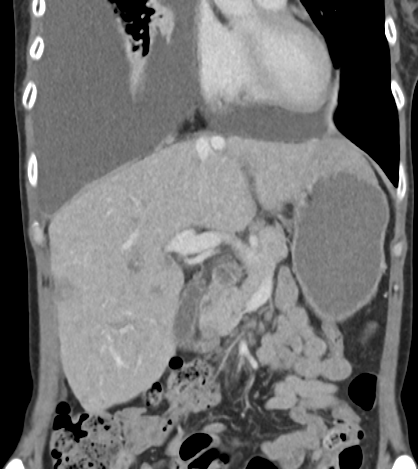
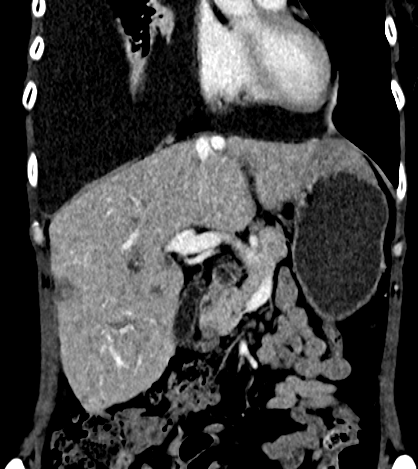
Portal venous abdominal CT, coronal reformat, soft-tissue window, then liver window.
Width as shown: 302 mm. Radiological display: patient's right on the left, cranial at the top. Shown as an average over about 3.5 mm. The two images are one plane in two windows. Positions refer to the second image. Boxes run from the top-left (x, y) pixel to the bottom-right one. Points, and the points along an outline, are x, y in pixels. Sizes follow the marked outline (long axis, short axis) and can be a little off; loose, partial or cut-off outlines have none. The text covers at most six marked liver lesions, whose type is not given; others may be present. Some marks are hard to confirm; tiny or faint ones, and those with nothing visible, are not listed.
{"findings": "Three marked liver lesions are seen on this plane. (1) Hypoattenuating lesion, 18 by 16 mm, in the right lobe, outline 57,278 66,278 74,286 75,288 70,298 64,299 63,301 59,301 55,298 54,284. (2) 13 by 11 mm round hypoattenuating focal lesion in the liver, outline 135,255 139,256 142,260 141,267 138,272 133,272 127,266 128,260. (3) Hypoattenuating lesion, 7 mm, in the liver, outline 154,286 158,286 161,291 160,294 155,294 154,292 152,292.", "appearance": "Lesion 1 measures about 70 HU against about 100 HU in the liver around it.", "impression": "Three liver lesions, the largest 1.8 cm on this plane. All are hypoattenuating to the liver."}